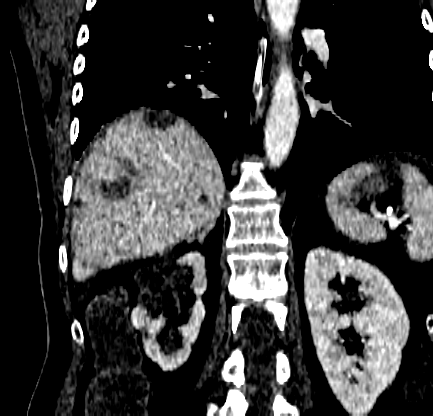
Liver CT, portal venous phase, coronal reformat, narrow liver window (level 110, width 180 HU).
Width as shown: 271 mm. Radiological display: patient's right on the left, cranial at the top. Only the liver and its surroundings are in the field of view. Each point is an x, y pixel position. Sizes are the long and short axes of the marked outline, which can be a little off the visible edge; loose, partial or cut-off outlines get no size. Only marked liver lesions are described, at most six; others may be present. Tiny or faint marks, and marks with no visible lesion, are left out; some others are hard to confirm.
- Findings: This plane shows three marked liver lesions. (1) Hypoattenuating lesion, in the right hepatic lobe, at (117, 189). (2) 21 x 12 mm hypoattenuating focal lesion in the right lobe, subcapsular, at (162, 120). (3) Hypoattenuating lesion in the liver, at (204, 201). Only its margin lies in this plane.
- Appearance: Lesion 1's attenuation is about 65 HU; the adjacent liver is about 125 HU. It enhances only in part, measuring from about 35 to 105 HU.
- Impression: Three liver lesions on this plane. All are hypoattenuating to the liver.